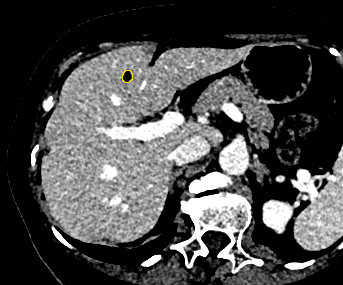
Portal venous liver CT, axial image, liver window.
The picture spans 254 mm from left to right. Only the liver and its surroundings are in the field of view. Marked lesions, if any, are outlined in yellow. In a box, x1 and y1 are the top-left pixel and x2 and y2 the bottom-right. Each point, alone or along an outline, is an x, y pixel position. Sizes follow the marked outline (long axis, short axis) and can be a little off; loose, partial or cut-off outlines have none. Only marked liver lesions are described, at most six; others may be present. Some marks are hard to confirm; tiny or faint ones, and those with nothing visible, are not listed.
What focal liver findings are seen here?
There is a hypoattenuating focal lesion in the liver, measuring about 8 mm.